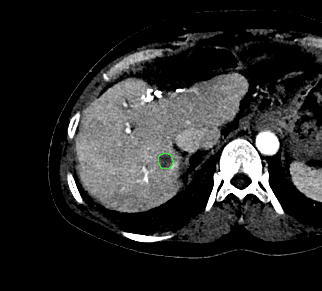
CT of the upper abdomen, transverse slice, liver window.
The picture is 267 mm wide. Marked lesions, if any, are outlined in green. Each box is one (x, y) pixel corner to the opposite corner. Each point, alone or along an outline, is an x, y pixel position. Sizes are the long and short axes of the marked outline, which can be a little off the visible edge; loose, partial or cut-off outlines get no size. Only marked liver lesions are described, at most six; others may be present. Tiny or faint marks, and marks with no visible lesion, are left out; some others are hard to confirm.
{"findings": "Round hypoattenuating lesion in the right hepatic lobe, about 12 x 11 mm.", "appearance": "It is hypoattenuating to the liver parenchyma by about 45 HU (60 versus 105 HU).", "impression": "Round hypoattenuating lesion in the right hepatic lobe, up to 1.2 cm here."}